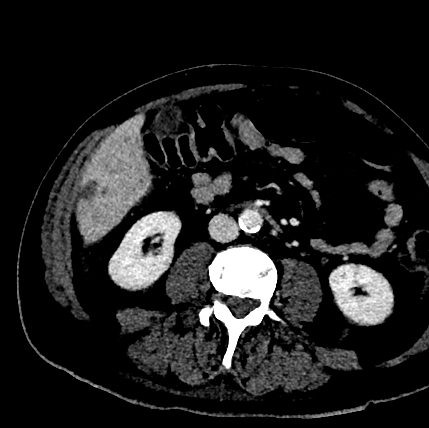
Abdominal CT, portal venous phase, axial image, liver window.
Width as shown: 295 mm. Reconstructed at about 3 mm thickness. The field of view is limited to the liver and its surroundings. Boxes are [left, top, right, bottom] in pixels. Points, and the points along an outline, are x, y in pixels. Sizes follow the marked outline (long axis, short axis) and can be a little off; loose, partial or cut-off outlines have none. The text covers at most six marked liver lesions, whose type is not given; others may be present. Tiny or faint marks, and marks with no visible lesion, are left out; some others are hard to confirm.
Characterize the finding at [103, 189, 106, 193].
Hypoattenuating lesion in the right hepatic lobe, about 0.3 cm. It is too small to characterize.
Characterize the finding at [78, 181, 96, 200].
Ovoid hypoattenuating lesion in the right lobe, about 1.5 x 1.1 cm. It measures about 35 HU against about 90 HU in the liver around it. Its margin is well defined.